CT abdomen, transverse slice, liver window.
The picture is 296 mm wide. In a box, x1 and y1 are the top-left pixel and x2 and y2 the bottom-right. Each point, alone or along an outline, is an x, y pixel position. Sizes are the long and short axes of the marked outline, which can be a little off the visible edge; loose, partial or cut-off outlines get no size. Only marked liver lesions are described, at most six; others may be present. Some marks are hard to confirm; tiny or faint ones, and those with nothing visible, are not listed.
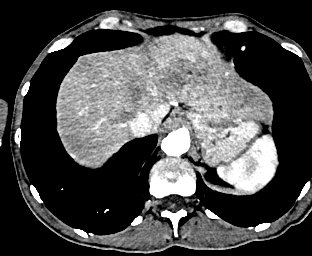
{"findings": "A large lobulated faintly hypoattenuating mass is seen in the left lobe.", "appearance": "Its attenuation is about 75 HU; the adjacent liver is about 90 HU. It may consist of adjoining lesions.", "position": "(185, 73).", "impression": "Large lobulated faintly hypoattenuating mass in the left lobe."}